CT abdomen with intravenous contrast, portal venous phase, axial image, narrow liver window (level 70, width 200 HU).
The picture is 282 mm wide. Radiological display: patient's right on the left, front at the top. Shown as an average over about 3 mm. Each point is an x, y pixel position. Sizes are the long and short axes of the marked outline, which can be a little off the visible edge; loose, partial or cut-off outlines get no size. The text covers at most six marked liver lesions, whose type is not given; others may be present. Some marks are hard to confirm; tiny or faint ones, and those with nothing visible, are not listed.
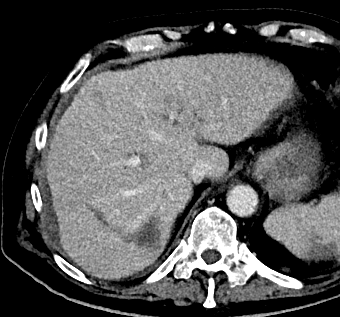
Findings: This slice shows a hypoattenuating, poorly enhancing mass in the right liver lobe, toward the back, about 3.2 x 2.6 cm. Its attenuation is about 50 HU; the adjacent liver is about 90 HU.
Impression: Hypoattenuating, poorly enhancing mass in the right liver lobe, 3.2 cm on this slice.